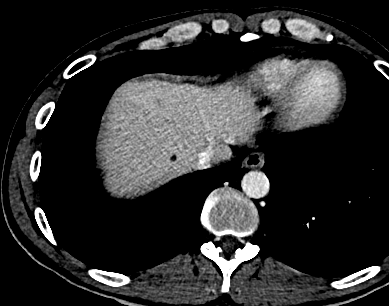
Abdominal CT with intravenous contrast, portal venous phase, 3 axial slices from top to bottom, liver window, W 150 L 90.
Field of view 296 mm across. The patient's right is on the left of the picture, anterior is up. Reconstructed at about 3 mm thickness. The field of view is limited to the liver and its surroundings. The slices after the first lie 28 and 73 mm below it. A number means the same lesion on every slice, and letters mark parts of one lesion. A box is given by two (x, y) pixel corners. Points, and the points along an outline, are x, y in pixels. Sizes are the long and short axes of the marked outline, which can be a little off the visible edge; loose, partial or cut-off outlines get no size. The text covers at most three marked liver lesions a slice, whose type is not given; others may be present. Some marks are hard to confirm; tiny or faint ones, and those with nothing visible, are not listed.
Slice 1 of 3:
(1) Hypoattenuating lesion in the liver, about 6 mm. At this size it is too small to characterize. It lies within (170, 154)-(176, 160).
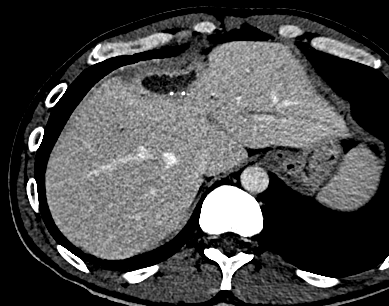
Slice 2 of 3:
No liver lesion is outlined on this slice.
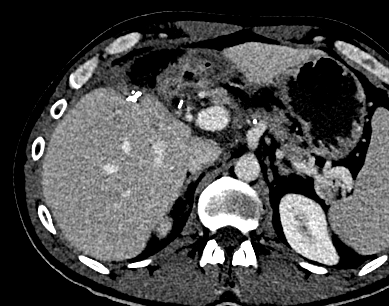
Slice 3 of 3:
No marked lesion here.
Summary: One liver lesion is marked in the scan.